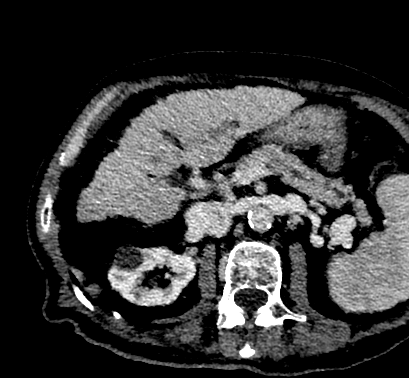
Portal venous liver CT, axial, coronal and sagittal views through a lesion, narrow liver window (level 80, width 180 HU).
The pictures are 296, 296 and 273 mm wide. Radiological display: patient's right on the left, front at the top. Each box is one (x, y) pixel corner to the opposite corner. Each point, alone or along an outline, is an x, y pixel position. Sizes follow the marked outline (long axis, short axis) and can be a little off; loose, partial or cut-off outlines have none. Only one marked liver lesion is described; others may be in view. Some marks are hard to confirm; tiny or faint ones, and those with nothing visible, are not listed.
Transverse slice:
Hypoattenuating focal lesion in the left liver lobe. Its attenuation is about 65 HU; the adjacent liver is about 100 HU. It lies at (231, 125).
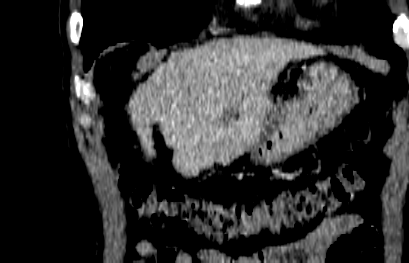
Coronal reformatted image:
12 x 9 mm. Location on the image: (222, 111) to (238, 124).
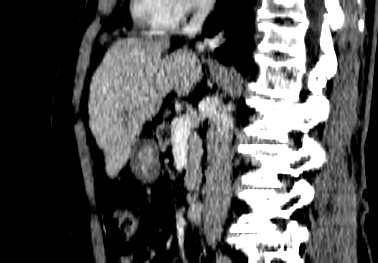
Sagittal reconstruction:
10 x 7 mm. It lies within (121, 111) to (130, 124).
Conclusion: Hypoattenuating focal lesion in the left liver lobe.